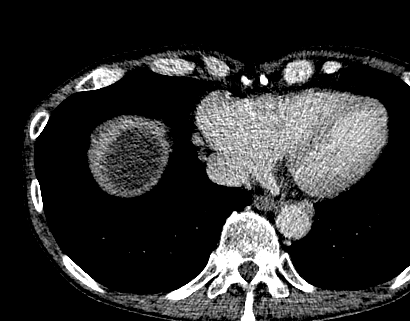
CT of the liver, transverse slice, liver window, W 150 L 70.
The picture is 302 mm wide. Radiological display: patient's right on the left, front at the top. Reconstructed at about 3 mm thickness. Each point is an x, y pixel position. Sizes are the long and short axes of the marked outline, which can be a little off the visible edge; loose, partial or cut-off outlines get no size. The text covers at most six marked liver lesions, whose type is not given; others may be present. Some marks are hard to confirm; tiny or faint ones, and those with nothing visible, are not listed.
Description: A round hypoattenuating lesion is seen in the right liver lobe, subcapsular. It is larger on the slices below. It measures about 30 HU against about 65 HU in the liver around it. Position: (135, 158).
Summary: Round hypoattenuating lesion in the right liver lobe on this slice.